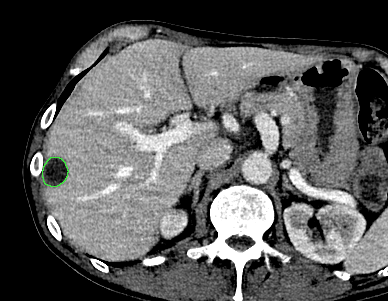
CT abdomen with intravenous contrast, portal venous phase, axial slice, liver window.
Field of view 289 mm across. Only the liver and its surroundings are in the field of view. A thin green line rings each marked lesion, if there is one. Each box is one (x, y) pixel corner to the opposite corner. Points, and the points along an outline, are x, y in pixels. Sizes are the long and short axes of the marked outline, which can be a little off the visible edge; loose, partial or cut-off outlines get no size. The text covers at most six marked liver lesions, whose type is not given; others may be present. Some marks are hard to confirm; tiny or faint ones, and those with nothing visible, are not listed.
Findings: This slice shows a hypoattenuating lesion in the right lobe, about 21 by 18 mm. It is hypoattenuating to the liver parenchyma by about 95 HU (15 versus 110 HU). It is well defined.
Impression: Hypoattenuating lesion, 2.1 cm, in the right lobe.